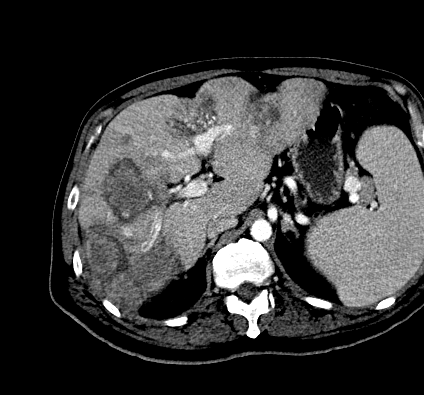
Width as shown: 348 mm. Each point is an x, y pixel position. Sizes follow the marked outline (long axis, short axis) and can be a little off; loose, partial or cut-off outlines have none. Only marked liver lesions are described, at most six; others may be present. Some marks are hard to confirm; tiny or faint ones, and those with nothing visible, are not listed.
CT of the upper abdomen, transverse slice, liver window, W 200 L 90.
{"findings": "There are at least six marked areas on this slice; they are parts of at least four liver lesions. (1a) Large lobulated hypoattenuating part in the right lobe, at (110, 258). (1b) Hypoattenuating part, 55 by 43 mm, in the right hepatic lobe, at (126, 189). (1c) Hypoattenuating part in the left lobe, at (264, 113). (2) Lobulated hypoattenuating lesion mainly in the left lobe, at (206, 104). (3) Hypoattenuating lesion, 9 mm, in the right hepatic lobe, toward the front, at (126, 139). (4) Hypoattenuating lesion, in the liver, at (180, 130).", "appearance": "Part 1a is hypoattenuating to the liver parenchyma by about 35 HU (65 versus 100 HU). Its outline is notched, as when neighboring lesions touch.", "impression": "Multiple liver lesions in both lobes. All are hypoattenuating to the liver."}